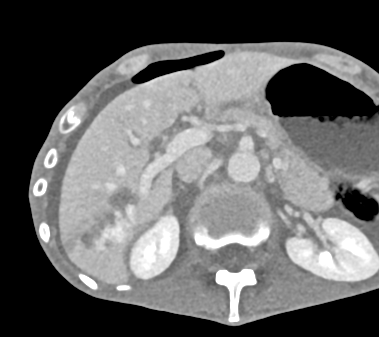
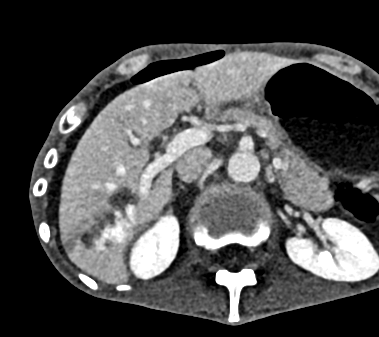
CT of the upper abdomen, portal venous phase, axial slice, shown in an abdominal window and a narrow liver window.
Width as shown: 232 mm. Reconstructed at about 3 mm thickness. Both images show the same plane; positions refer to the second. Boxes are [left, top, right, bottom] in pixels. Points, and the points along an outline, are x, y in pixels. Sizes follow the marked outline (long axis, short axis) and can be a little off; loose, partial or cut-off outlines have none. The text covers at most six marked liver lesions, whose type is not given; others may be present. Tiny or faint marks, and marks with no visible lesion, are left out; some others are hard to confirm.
On this image: A heterogeneously enhancing mass lesion is seen in the right lobe, toward the back; it measures about 44 by 22 mm on this slice. Its values run from about 50 to 190 HU. It lies within [84, 189, 139, 250].
Impression: Heterogeneously enhancing mass lesion in the right lobe, up to 4.4 cm here.